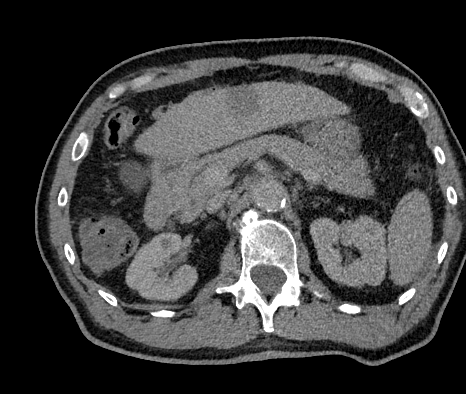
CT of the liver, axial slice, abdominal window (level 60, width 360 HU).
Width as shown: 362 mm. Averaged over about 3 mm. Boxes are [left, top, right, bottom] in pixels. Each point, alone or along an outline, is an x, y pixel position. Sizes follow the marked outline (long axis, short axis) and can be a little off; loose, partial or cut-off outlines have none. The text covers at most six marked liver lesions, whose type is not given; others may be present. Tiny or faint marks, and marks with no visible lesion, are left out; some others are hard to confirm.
On this image: A rounded hypoattenuating lesion is seen in the left lobe, abutting the liver capsule. This slice passes near its lower end. Its attenuation is about 45 HU; the adjacent liver is about 70 HU. It lies at (242, 101).
Summary: Rounded hypoattenuating lesion in the left lobe on this slice.